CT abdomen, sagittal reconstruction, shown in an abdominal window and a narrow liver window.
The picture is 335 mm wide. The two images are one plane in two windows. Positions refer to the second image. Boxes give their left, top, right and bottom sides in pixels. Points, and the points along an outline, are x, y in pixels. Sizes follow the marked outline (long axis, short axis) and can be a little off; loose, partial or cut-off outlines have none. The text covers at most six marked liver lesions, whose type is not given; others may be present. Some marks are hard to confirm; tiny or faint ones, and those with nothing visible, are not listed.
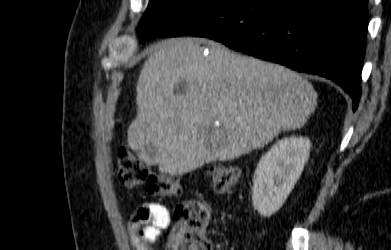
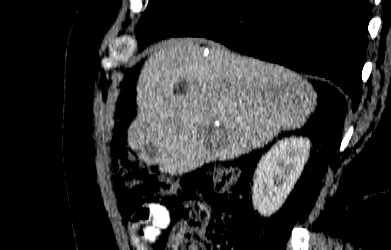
At least three marked liver lesions are seen on this plane. (1) 27 x 21 mm hypoattenuating focal lesion in the right hepatic lobe, outline (210, 124) (212, 124) (213, 126) (220, 126) (222, 124) (227, 133) (226, 146) (222, 148) (221, 151) (217, 151) (216, 153) (210, 153) (204, 144) (205, 128) (209, 126). (2) Ovoid hypoattenuating lesion, 17 x 12 mm, in the right lobe, outline (180, 79) (187, 79) (188, 88) (186, 92) (184, 93) (184, 95) (175, 95) (175, 93) (173, 92) (173, 86) (174, 84) (179, 82). (3) Hypoattenuating focal lesion, 16 x 12 mm, in the right liver lobe, outline (149, 142) (151, 145) (156, 145) (158, 147) (158, 153) (157, 155) (154, 155) (153, 158) (149, 158) (148, 155) (146, 155) (145, 153) (141, 151) (141, 147) (143, 145) (148, 145). Lesion 1's attenuation is about 50 HU; the adjacent liver is about 70 HU.